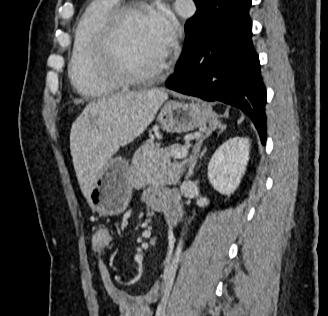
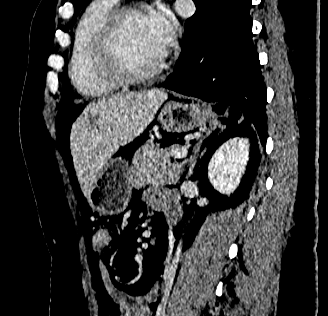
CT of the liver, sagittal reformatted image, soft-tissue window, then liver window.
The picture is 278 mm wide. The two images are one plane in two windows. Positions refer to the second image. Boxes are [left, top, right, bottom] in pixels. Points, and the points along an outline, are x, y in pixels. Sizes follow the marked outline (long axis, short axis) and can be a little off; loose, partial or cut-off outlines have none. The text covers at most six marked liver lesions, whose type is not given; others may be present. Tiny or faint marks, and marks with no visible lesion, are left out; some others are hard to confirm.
- Findings: Hypoattenuating focal lesion in the left hepatic lobe.
- Appearance: It is hypoattenuating to the liver parenchyma by about 30 HU (55 versus 85 HU).
- Position: (90, 119).
- Impression: Hypoattenuating focal lesion in the left hepatic lobe.